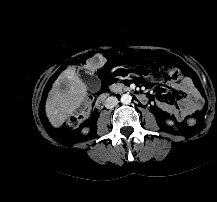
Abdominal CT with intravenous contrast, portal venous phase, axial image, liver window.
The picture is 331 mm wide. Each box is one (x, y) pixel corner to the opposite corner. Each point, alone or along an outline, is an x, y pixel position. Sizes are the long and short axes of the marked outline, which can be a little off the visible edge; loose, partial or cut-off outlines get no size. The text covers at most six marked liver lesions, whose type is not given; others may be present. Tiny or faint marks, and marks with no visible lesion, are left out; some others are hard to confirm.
This slice shows two marked areas that join into one lesion outside it. (1a) Rounded hypoattenuating part in the right liver lobe, at (64, 85). This slice passes near its lower end. (1b) Faintly hypoattenuating part in the liver, subcapsular, at (94, 62). This slice passes near its lower end. Part 1a measures about 70 HU against about 90 HU in the liver around it.